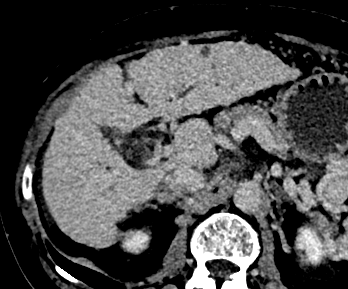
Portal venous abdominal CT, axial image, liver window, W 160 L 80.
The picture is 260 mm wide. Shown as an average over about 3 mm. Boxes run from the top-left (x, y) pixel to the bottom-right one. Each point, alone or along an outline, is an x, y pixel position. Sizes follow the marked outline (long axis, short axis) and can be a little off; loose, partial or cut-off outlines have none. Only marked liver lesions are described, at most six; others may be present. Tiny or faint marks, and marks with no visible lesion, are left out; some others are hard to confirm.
FINDINGS: A hypoattenuating focal lesion is seen in the left hepatic lobe. It is larger on the slices above. Position: (205, 51).
Summary: Hypoattenuating focal lesion in the left hepatic lobe.